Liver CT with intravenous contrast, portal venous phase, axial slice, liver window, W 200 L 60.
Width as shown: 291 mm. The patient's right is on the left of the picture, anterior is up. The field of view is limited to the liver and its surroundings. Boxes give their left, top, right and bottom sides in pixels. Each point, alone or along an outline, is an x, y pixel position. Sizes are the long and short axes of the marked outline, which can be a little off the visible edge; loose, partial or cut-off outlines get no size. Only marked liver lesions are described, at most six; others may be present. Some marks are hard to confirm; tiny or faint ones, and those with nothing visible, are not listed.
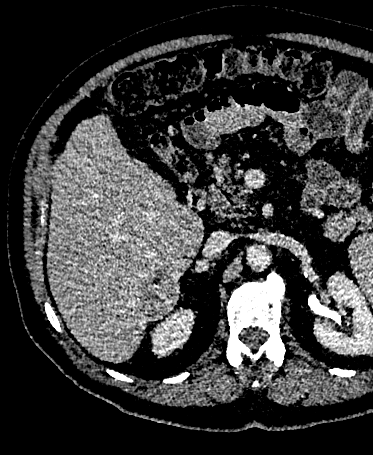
FINDINGS: There is a round hypoattenuating lesion in the right liver lobe, measuring about 3.5 x 3.0 cm. It measures about 60 HU against about 80 HU in the liver around it. It is partially enhancing, ranging from about 15 to 105 HU. Its bounding box is left=139, top=272, right=176, bottom=315.
Summary: Round hypoattenuating lesion in the right liver lobe, 3.5 cm on this slice.